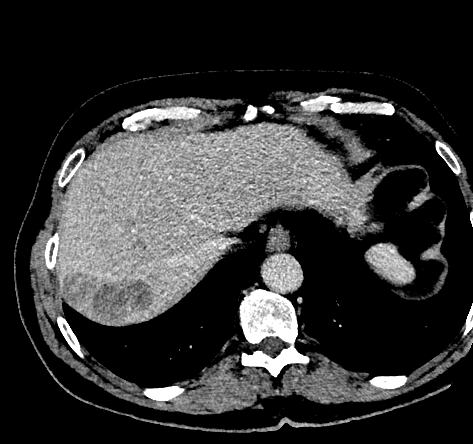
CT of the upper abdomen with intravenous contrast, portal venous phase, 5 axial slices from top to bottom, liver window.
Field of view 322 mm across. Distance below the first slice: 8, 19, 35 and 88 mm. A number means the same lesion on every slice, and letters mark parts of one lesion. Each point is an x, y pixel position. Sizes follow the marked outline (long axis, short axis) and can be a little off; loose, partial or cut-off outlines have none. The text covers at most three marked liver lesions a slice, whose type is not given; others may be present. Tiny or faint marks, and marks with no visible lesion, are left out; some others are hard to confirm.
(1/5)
(1) This slice shows a hypoattenuating lesion in the right lobe, about 6.2 x 2.6 cm overall. It measures about 55 HU against about 85 HU in the liver around it. It may consist of adjoining lesions.
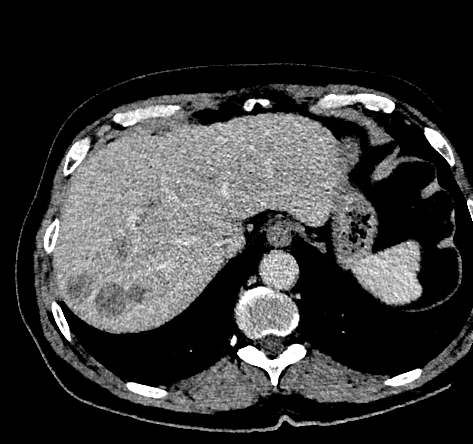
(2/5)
This slice shows three marked areas, which belong to two liver lesions. (1a) Oval hypoattenuating, poorly enhancing part, 3.7 x 2.3 cm, in the right liver lobe, posteriorly, at (111, 300). (1b) 2.1 x 1.8 cm rounded hypoattenuating part in the right hepatic lobe, posteriorly, at (78, 288). (2) 1.5 x 1.4 cm round hypoattenuating focal lesion in the right liver lobe, at (122, 246). Part 1a is hypoattenuating to the liver parenchyma by about 35 HU (50 versus 85 HU).
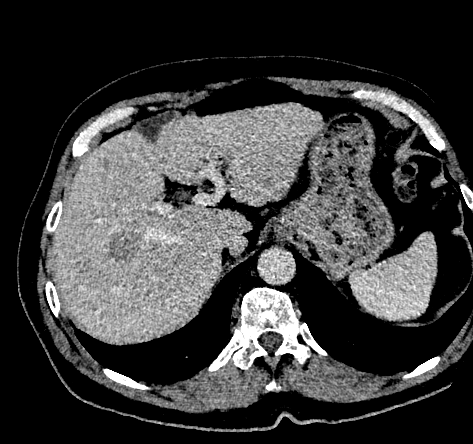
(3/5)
Two focal liver lesions are marked on this slice. (2) 2.3 x 2.0 cm hypoattenuating focal lesion in the right hepatic lobe, at (123, 247). (3) Hypoattenuating lesion, 0.6 cm, in the right hepatic lobe, anteriorly, at (105, 162). Lesion 3 is too small to characterize. Lesion 2 measures about 60 HU against about 85 HU in the liver around it.
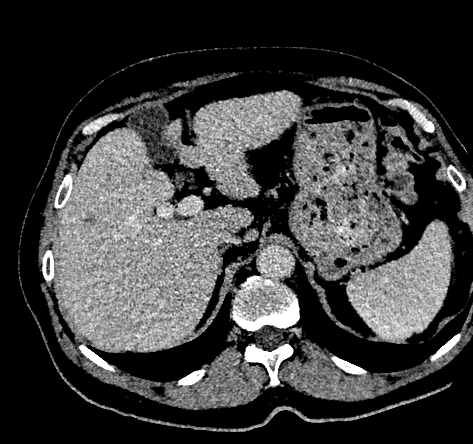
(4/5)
(4) There is a hypoattenuating lesion in the right lobe, measuring about 0.7 x 0.5 cm. At this size it is too small to characterize. Location on the image: (90, 220).
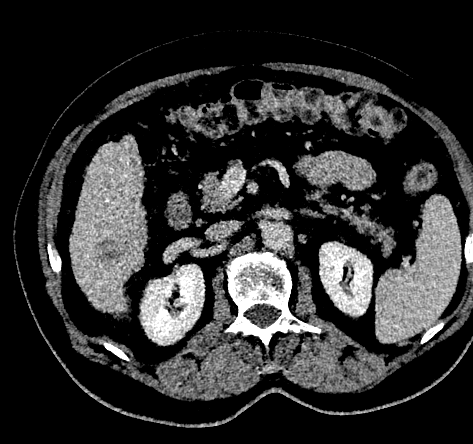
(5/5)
(5) There is a hypoattenuating focal lesion in the right liver lobe. Its attenuation is about 60 HU; the adjacent liver is about 85 HU. Location on the image: (110, 249).
Summary: These slices show five marked liver lesions in the right lobe. The largest spans 61 mm transverse, 33 mm anteroposterior and 27 mm craniocaudal, volume about 21 mL.